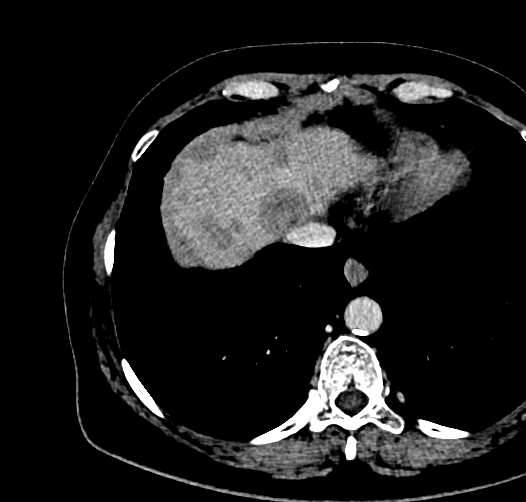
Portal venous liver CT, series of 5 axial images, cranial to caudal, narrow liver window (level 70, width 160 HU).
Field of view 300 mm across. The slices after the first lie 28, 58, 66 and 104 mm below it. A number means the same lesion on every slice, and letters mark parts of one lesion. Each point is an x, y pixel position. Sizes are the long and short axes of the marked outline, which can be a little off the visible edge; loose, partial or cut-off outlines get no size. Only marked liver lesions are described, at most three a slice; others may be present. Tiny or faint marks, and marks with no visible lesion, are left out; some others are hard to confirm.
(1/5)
There are four marked areas on this slice; they are parts of two liver lesions. (1a) Hypoattenuating part, 31 x 25 mm, in the liver, at (284, 209). (1b) Faintly hypoattenuating part, in the right lobe, at (224, 239). (2) Hypoattenuating focal lesion in the liver, at (204, 150). It is larger on the slices below. Part 1a is hypoattenuating to the liver parenchyma by about 30 HU (60 versus 90 HU).
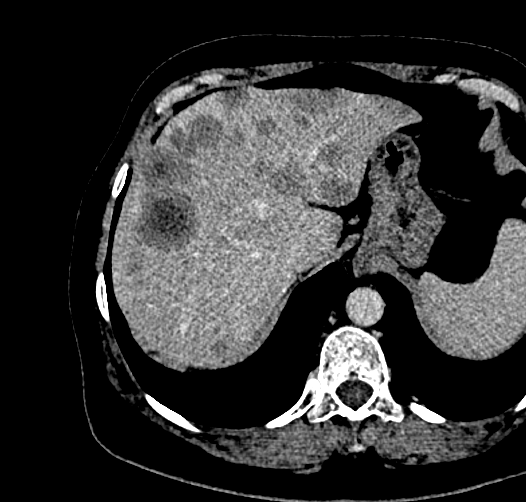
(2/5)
There are at least eight marked areas on this slice; they are parts of at least six liver lesions. (2a) Hypoattenuating part, 82 x 37 mm overall, mostly in the right hepatic lobe, at (168, 219). (1) Hypoattenuating lesion, in the liver, at (289, 180). This slice passes near its lower end. (3a) Hypoattenuating part, 29 x 15 mm, in the left lobe, subcapsular, at (307, 105). Part 2a is hypoattenuating to the liver parenchyma by about 30 HU (50 versus 80 HU). Its outline is notched, as when neighboring lesions touch.
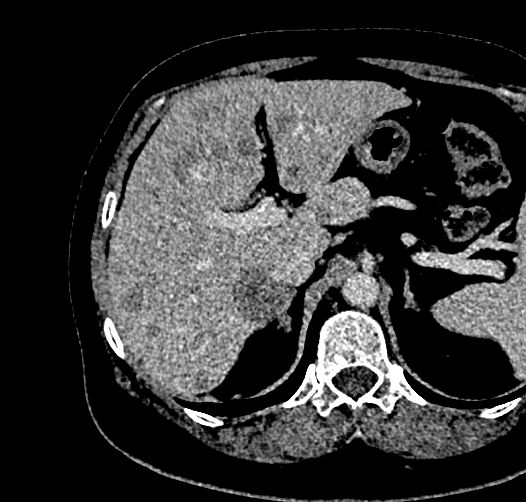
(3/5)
This slice shows at least seven marked liver lesions. (4) 35 x 32 mm rounded hypoattenuating lesion mainly in the right lobe, at (258, 297). (5) 16 x 12 mm hypoattenuating focal lesion in the right lobe, at (133, 299). (6) Slightly hypoattenuating lesion, in the right lobe, at (192, 153). Lesion 4's attenuation is about 55 HU; the adjacent liver is about 80 HU.
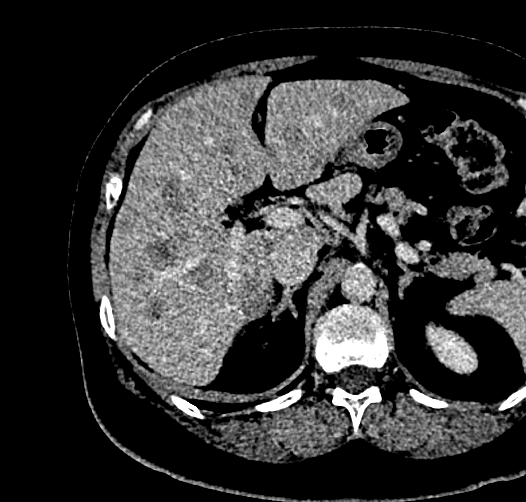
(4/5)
There are at least six marked areas on this slice; they are parts of at least five liver lesions. (4) Hypoattenuating focal lesion, in the right hepatic lobe, abutting the liver capsule, at (257, 296). (7a) Ovoid hypoattenuating part in the right liver lobe, at (171, 190). It is larger on the slices below. (8) Round hypoattenuating focal lesion, 18 x 17 mm, in the right liver lobe, at (164, 252). Lesion 4 is hypoattenuating to the liver parenchyma by about 20 HU (60 versus 80 HU).
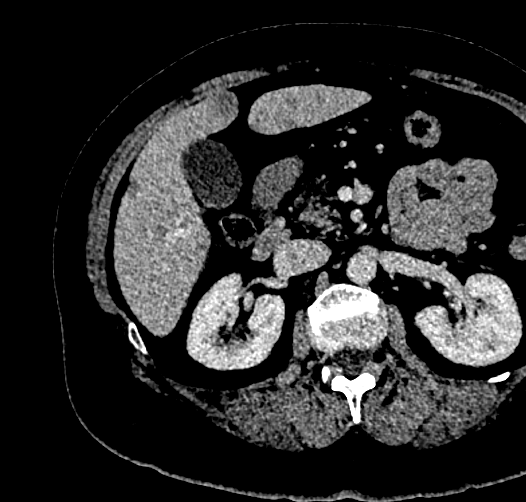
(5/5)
(9) A faintly hypoattenuating lesion is seen in the liver. Its attenuation is about 55 HU; the adjacent liver is about 70 HU. Position: (223, 104).
Impression: More than 15 liver lesions are marked in the scan in both lobes. The largest is 8.2 x 8.0 x 6.5 cm in extent (transverse x anteroposterior x craniocaudal), about 60 mL.